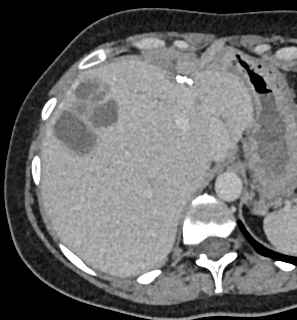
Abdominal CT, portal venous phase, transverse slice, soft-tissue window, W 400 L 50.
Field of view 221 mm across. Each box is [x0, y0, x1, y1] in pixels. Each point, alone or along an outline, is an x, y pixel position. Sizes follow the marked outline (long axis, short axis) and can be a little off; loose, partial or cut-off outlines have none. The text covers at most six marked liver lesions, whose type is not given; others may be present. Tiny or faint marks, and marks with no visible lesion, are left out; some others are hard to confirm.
Hypoattenuating mass lesion in the right hepatic lobe, about 5.8 x 4.0 cm. It measures about 35 HU against about 110 HU in the liver around it. It is partially enhancing, ranging from about 15 to 80 HU. Its margin is well defined. Outline: 86,79 95,79 108,86 107,97 116,103 117,117 113,123 95,128 96,140 94,146 87,153 79,154 71,150 55,135 54,125 62,112 74,99 74,89 81,81.